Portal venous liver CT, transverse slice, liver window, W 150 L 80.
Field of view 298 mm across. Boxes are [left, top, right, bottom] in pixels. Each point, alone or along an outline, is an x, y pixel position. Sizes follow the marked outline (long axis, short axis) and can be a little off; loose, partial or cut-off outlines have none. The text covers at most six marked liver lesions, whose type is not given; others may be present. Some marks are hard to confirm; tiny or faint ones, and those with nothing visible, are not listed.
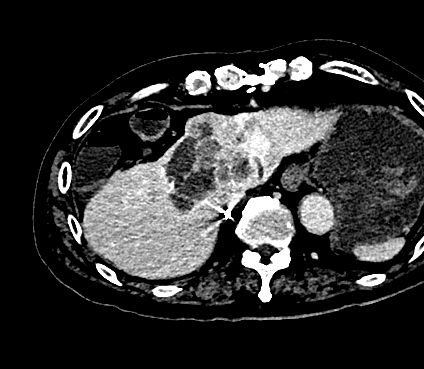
There is a large hypoattenuating mass lesion in the liver. Its attenuation is about 65 HU; the adjacent liver is about 115 HU. It enhances only in part, measuring from about 25 to 140 HU. Location on the image: (203, 160).